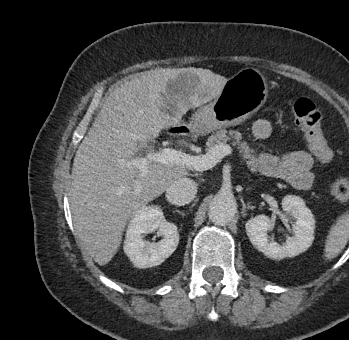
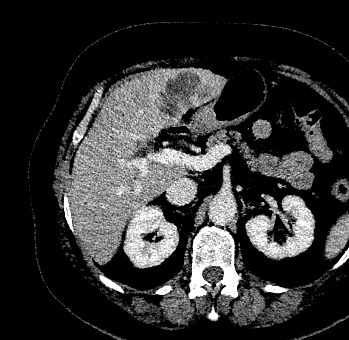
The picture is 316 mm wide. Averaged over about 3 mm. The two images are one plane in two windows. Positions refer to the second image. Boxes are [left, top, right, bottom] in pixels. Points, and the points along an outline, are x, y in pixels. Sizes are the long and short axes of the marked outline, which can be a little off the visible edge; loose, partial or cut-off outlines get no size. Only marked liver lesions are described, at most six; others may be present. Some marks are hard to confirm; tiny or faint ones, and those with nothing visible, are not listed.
CT abdomen with intravenous contrast, portal venous phase, axial slice, shown in an abdominal window and a narrow liver window.
Findings: Oval hypoattenuating, poorly enhancing mass in the left liver lobe, about 48 by 34 mm. It measures about 40 HU against about 80 HU in the liver around it. Its edge follows 181,70 192,70 199,77 201,82 209,89 209,95 207,98 186,108 178,115 170,116 161,110 161,106 163,104 164,99 164,92 168,80.
Summary: Oval hypoattenuating, poorly enhancing mass, 4.8 cm, in the left liver lobe.